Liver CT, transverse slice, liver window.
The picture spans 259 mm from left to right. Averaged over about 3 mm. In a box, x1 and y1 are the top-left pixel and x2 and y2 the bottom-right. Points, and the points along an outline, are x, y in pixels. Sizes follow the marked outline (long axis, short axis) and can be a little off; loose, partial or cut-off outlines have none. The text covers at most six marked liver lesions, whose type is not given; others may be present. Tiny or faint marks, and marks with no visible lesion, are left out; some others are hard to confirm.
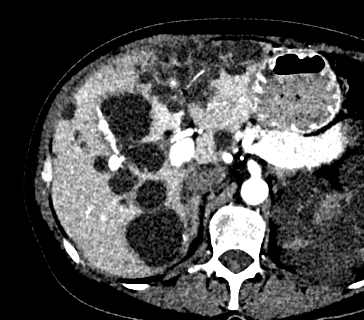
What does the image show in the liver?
There are nine marked areas on this slice; they are parts of six liver lesions. (1) Lobulated hypoattenuating lesion mainly in the left lobe, 9.0 x 4.5 cm overall, outline 240,37 259,44 262,59 239,74 222,71 212,81 213,94 203,106 173,112 140,78 141,70 159,63 162,53 168,53 169,62 176,64 173,54 183,45 196,49 204,41. (2a) Hypoattenuating part, 7.6 x 4.2 cm overall, in the right lobe, within x1=109 y1=172 x2=185 y2=267. (2b) 4.1 x 3.7 cm rounded hypoattenuating part mostly in the right hepatic lobe, within x1=101 y1=92 x2=151 y2=149. (2c) Oval hypoattenuating part, 2.8 x 1.9 cm, mainly in the right lobe, within x1=127 y1=144 x2=162 y2=172. (3) 1.6 x 1.5 cm round hypoattenuating focal lesion in the liver, within x1=213 y1=130 x2=232 y2=150. (4) Ovoid hypoattenuating lesion, 1.4 x 1.0 cm, in the right lobe, toward the front, within x1=61 y1=102 x2=75 y2=119.
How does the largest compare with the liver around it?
Lesion 1's attenuation is about 30 HU; the adjacent liver is about 100 HU. It is heterogeneous, ranging from about 5 to 70 HU. It could be a cluster of lesions or two adjacent lesions that have merged.